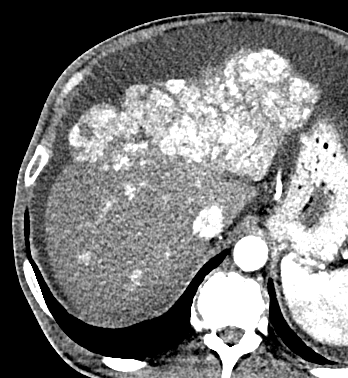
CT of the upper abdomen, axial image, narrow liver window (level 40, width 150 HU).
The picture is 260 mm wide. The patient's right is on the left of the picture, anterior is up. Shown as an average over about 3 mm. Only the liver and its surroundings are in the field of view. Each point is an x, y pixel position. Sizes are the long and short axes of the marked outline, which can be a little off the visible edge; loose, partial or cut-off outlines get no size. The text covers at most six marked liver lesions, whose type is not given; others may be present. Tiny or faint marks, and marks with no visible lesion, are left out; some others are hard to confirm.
Description: Large hyperattenuating mass lesion in the liver. It is hyperattenuating to the liver parenchyma by about 55 HU (80 versus 25 HU). Its attenuation is heterogeneous. It may consist of adjoining lesions. It lies at (233, 117).
IMPRESSION: Large hyperattenuating mass lesion in the liver.